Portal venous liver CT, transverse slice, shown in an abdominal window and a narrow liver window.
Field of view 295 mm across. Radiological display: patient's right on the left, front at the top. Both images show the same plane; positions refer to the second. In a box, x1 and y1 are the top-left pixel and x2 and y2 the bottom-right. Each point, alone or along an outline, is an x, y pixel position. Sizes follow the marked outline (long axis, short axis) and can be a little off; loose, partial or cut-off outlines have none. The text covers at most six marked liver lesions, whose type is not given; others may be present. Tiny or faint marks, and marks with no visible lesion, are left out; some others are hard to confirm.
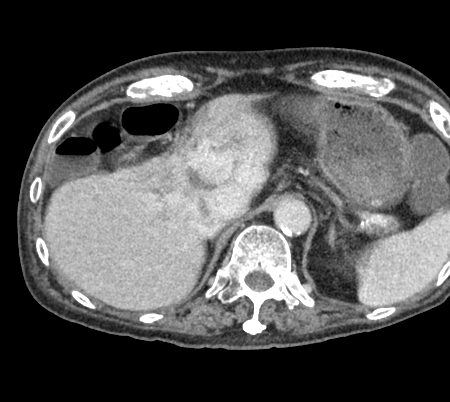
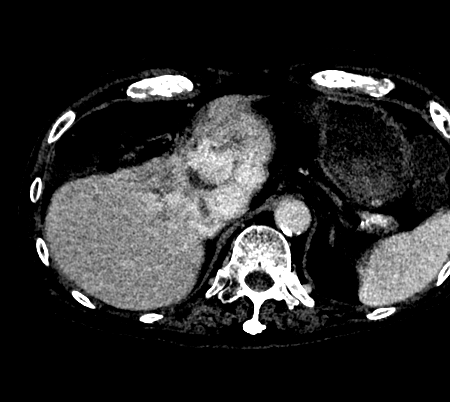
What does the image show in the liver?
A lesion with heterogeneous enhancement is seen in the liver.
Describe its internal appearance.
It ranges from about 75 to 190 HU.
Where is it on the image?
Position: (218, 182).